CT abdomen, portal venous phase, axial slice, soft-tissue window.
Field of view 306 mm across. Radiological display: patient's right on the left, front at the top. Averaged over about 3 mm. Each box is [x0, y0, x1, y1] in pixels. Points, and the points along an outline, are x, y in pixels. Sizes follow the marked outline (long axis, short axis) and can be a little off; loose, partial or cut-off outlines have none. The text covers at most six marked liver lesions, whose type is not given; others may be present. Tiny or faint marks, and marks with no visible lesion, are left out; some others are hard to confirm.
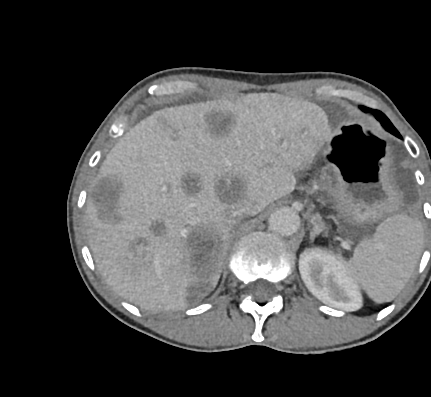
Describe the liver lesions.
This slice shows at least seven marked areas, which belong to at least five liver lesions. (1a) 56 by 30 mm poorly enhancing, hypoattenuating part in the liver, within [182, 225, 224, 302]. (2a) Ovoid poorly enhancing, hypoattenuating part, in the right liver lobe, at (105, 195). It is larger on the slices below. (3) 26 by 23 mm hypoattenuating, poorly enhancing lesion in the liver, within [213, 174, 246, 204]. (4) Round hypoattenuating, poorly enhancing lesion, 23 by 22 mm, in the liver, within [204, 109, 235, 137]. (5) Rounded poorly enhancing, hypoattenuating lesion, in the liver, at (192, 184). This slice passes near its lower end. (1b) Round hypoattenuating part, 15 by 12 mm, in the right hepatic lobe, within [130, 237, 149, 253].
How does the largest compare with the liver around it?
Part 1a is hypoattenuating to the liver parenchyma by about 40 HU (50 versus 90 HU).